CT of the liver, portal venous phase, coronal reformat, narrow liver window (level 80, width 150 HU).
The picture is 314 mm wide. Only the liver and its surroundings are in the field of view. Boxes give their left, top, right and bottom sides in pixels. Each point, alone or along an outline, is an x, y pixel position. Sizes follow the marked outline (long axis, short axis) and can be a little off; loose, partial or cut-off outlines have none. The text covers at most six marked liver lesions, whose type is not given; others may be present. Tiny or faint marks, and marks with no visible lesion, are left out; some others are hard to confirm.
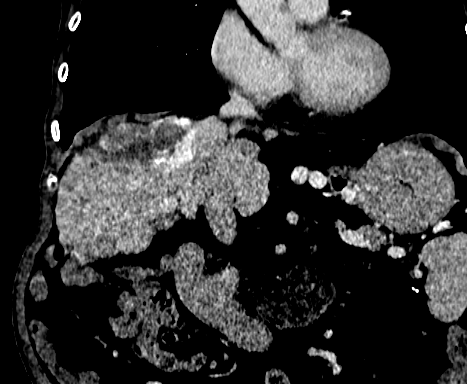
{"findings": "A poorly enhancing, hypoattenuating lesion is seen in the right liver lobe.", "appearance": "It is hypoattenuating to the liver parenchyma by about 35 HU (50 versus 85 HU).", "position": "It lies at (143, 143).", "impression": "Poorly enhancing, hypoattenuating lesion in the right liver lobe on this plane."}